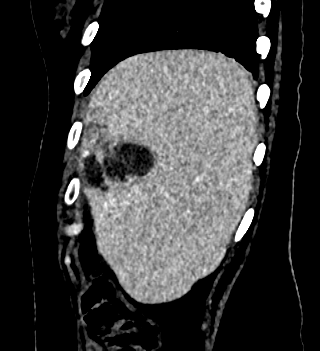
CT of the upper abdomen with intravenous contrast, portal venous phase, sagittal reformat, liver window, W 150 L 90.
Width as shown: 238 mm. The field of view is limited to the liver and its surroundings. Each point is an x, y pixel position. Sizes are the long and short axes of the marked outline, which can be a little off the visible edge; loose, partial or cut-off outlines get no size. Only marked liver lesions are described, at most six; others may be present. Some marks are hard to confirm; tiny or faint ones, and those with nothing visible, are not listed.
Findings: This plane shows a lobulated hypoattenuating mass in the right liver lobe. It measures about 35 HU against about 105 HU in the liver around it. It is partially enhancing, ranging from about 15 to 90 HU. It could be a cluster of lesions or two adjacent lesions that have merged. Position: (118, 161).
IMPRESSION: Lobulated hypoattenuating mass in the right liver lobe.